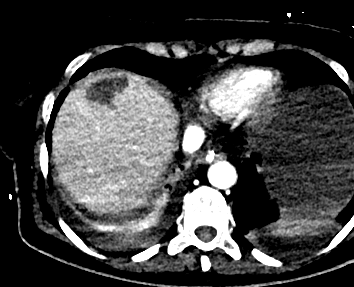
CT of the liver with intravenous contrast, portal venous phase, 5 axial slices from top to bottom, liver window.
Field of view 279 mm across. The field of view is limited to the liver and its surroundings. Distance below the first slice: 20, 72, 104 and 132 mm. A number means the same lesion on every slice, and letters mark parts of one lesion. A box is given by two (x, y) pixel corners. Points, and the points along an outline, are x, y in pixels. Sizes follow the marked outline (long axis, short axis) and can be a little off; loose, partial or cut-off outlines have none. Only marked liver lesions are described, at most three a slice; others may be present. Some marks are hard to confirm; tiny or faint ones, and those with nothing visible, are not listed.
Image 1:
(1) There is a hypoattenuating, poorly enhancing mass mainly in the right lobe, measuring about 35 by 22 mm. Its attenuation is about 55 HU; the adjacent liver is about 120 HU. It is well circumscribed. Location on the image: (86, 77)-(127, 105).
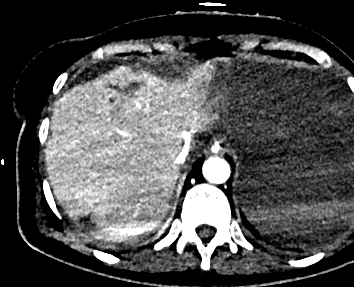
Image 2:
This slice shows two marked liver lesions. (2) Hypoattenuating focal lesion, in the liver, at (133, 86). It is larger on the slices below. (3) Hypoattenuating lesion, 4 mm, in the right liver lobe, toward the front, within (110, 98)-(113, 101). At this size, lesion 3 is too small to characterize.
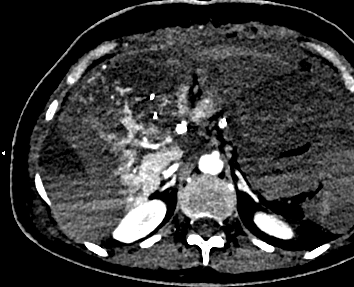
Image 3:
(2) This slice shows a large lobulated hypoattenuating mass lesion mainly in the right lobe. Its attenuation is about 55 HU; the adjacent liver is about 120 HU. Its attenuation is heterogeneous, from about 25 to 85 HU. It lies at (84, 177).
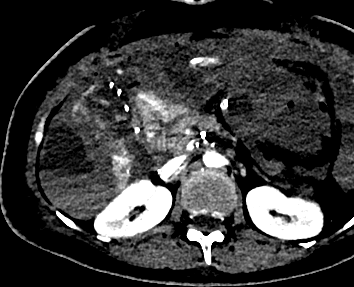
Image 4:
(2) There is a large lesion in the right liver lobe, abutting the liver capsule. It is partially enhancing, ranging from about 20 to 85 HU. Location on the image: (83, 176).
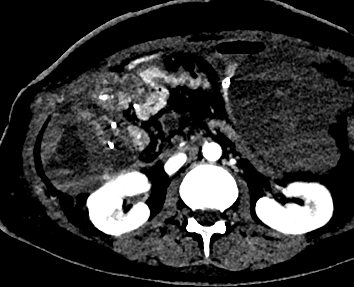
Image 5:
(2) Large lesion in the right hepatic lobe. It enhances only in part, measuring from about 20 to 75 HU. Position: (74, 154).
Conclusion: Three marked liver lesions are seen on these slices in the right lobe.